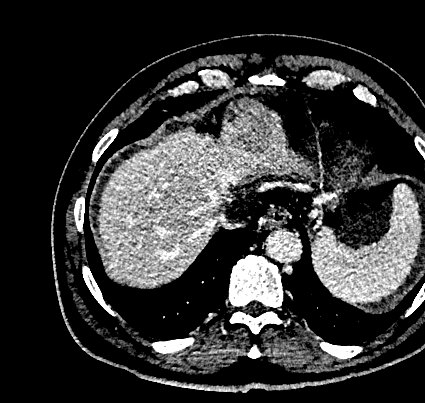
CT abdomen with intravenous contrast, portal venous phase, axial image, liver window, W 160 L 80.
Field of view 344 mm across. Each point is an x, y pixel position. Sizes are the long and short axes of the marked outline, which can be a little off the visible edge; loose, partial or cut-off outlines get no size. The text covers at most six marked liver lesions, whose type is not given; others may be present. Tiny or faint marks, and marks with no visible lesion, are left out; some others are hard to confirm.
Hypoattenuating lesion in the left lobe, about 49 x 40 mm. Its attenuation is about 80 HU; the adjacent liver is about 100 HU.